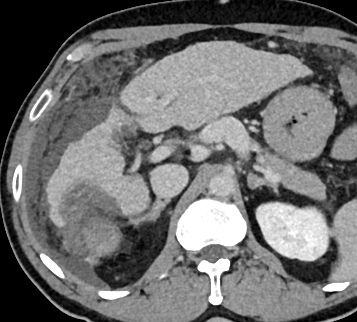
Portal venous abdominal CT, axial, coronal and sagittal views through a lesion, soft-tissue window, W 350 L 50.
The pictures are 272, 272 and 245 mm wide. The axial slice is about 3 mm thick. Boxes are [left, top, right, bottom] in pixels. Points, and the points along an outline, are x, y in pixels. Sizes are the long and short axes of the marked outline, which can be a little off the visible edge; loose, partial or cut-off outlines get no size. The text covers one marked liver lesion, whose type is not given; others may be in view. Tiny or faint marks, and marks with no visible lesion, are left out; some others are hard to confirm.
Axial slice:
There is a round hypoattenuating lesion in the right lobe, posteriorly, abutting the liver capsule, measuring about 5.7 x 4.8 cm. It is hypoattenuating to the liver parenchyma by about 60 HU (45 versus 105 HU). It enhances only in part, measuring from about 10 to 75 HU. Location on the image: [61, 185, 120, 255].
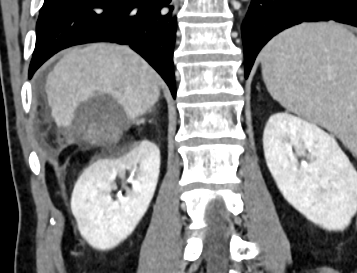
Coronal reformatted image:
4.9 x 3.9 cm. Position: [66, 96, 128, 141].
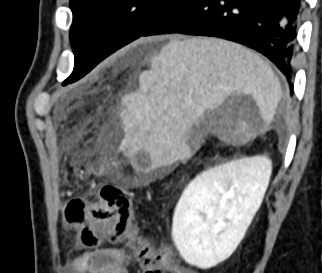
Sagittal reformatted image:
Position: (237, 119).
Conclusion: Round hypoattenuating lesion in the right lobe.